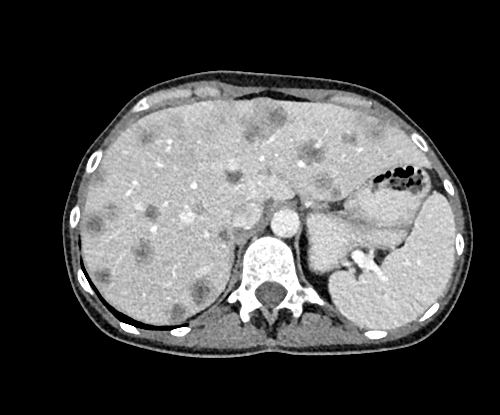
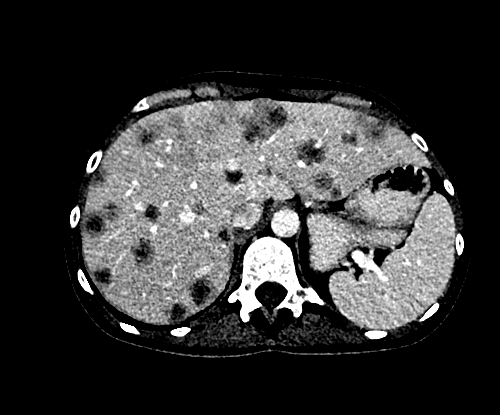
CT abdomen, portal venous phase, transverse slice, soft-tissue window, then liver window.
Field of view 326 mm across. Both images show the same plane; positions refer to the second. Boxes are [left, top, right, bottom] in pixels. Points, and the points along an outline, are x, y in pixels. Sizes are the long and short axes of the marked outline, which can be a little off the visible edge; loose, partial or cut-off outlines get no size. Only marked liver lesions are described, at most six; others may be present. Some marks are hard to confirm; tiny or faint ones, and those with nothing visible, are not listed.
Description: More than 12 liver lesions are marked on this slice. (1) Ovoid hypoattenuating lesion, in the left liver lobe, subcapsular, at (265, 118). It is larger on the slices below. (2) Lobulated hypoattenuating mass in the left lobe, 3.1 x 1.5 cm overall, outline 377,121 384,121 387,124 386,134 381,141 373,143 359,134 355,144 349,145 343,142 342,137 344,134 351,132 357,132 359,134 363,123. (3) 1.8 x 1.6 cm hypoattenuating, poorly enhancing lesion in the right lobe, posteriorly, outline 200,278 210,281 214,290 211,298 207,302 199,305 194,302 191,296 190,286 194,281. (4) 1.8 x 1.6 cm round hypoattenuating lesion in the left lobe, outline 308,141 315,142 323,149 324,155 321,161 307,164 298,158 298,148 303,143. (5) Hypoattenuating focal lesion in the right hepatic lobe, at (142, 251). This slice passes near its upper end. (6a) 1.4 x 1.4 cm poorly enhancing, hypoattenuating part in the right hepatic lobe, outline 92,214 101,215 104,219 103,229 99,233 90,233 85,229 85,221 87,217. Lesion 1 is hypoattenuating to the liver parenchyma by about 50 HU (95 versus 145 HU). It shows heterogeneous contrast enhancement, from about 55 to 120 HU.
Conclusion: Multiple liver lesions in both lobes. All are hypoattenuating to the liver.